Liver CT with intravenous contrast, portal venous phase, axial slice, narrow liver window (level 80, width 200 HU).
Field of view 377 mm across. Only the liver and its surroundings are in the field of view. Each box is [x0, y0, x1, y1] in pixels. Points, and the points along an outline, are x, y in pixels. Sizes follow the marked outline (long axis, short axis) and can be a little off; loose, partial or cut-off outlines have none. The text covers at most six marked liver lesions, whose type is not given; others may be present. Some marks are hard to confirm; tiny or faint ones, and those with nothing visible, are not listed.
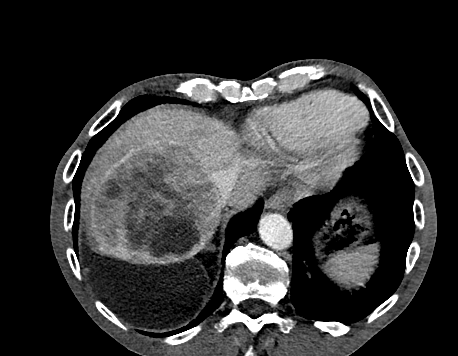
Hypoattenuating mass mainly in the right lobe, about 108 by 93 mm. Its attenuation is about 60 HU; the adjacent liver is about 90 HU. It is partially enhancing, ranging from about 15 to 90 HU. Its outline runs through 170,145 188,150 200,162 208,179 216,188 217,207 213,213 211,227 195,247 183,254 144,262 118,259 100,245 94,234 92,215 96,202 105,183 129,157 140,150 158,150.